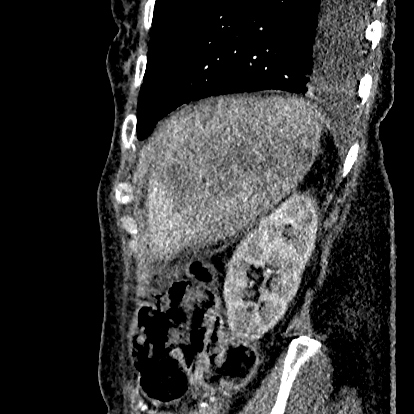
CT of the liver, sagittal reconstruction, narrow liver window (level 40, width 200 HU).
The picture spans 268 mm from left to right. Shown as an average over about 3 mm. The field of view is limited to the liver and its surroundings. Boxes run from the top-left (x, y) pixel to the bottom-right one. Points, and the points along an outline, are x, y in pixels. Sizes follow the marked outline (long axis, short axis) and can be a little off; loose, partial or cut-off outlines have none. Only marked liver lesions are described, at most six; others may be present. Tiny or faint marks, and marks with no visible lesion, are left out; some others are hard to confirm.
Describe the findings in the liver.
A large lesion is seen in the right hepatic lobe.
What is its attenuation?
It may consist of adjoining lesions.
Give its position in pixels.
Position: (198, 169).